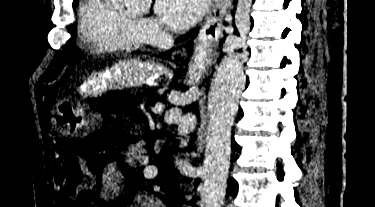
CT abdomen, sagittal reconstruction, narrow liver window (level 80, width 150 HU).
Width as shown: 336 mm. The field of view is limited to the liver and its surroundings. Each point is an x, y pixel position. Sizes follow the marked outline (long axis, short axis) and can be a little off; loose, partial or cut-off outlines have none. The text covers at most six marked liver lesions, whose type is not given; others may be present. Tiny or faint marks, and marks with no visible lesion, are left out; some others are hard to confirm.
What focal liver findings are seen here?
Hypoattenuating lesion in the left lobe.
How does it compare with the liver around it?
Its attenuation is about 35 HU; the adjacent liver is about 90 HU.
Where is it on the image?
It lies at (160, 79).